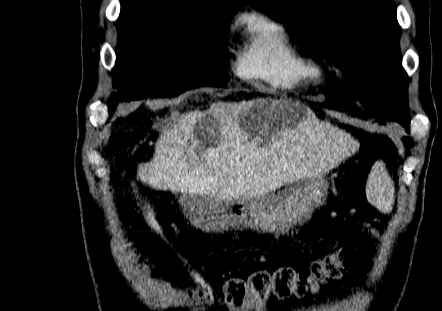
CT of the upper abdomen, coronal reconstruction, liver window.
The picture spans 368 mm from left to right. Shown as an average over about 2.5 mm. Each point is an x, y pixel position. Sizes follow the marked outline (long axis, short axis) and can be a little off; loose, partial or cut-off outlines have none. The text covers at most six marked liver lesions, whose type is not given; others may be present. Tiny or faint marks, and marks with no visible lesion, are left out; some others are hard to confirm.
One marked liver lesion appears as two separate parts on this plane. (1a) 60 by 39 mm hypoattenuating part in the left lobe, at (263, 121). (1b) Hypoattenuating part in the liver, at (206, 134). Part 1a is hypoattenuating to the liver parenchyma by about 50 HU (35 versus 85 HU).